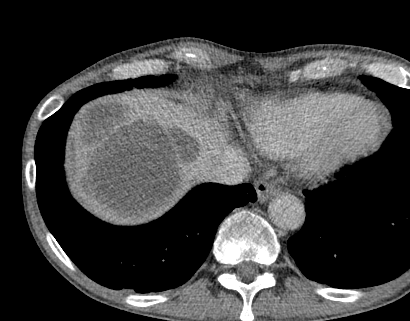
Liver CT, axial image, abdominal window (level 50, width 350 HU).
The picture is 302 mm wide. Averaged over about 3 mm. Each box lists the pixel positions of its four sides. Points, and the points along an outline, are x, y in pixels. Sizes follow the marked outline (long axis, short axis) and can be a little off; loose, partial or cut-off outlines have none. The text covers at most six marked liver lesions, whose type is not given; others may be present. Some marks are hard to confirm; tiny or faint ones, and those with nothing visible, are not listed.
Hypoattenuating mass lesion mostly in the right hepatic lobe, about 9.3 x 8.1 cm. It measures about 25 HU against about 80 HU in the liver around it. Position: left=78, top=100, right=198, bottom=217.